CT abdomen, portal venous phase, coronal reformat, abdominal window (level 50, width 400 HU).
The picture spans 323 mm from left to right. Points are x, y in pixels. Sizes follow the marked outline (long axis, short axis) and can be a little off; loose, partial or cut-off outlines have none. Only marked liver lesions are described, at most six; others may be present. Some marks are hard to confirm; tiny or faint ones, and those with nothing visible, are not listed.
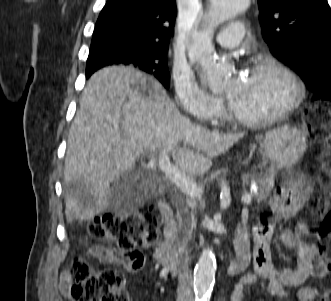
Description: Two focal liver lesions are marked on this plane. (1) 38 by 26 mm oval hypoattenuating lesion in the right lobe, at (79, 189). (2) Ovoid hypoattenuating lesion, 30 by 20 mm, mainly in the right lobe, abutting the liver capsule, at (144, 87). Lesion 1 is hypoattenuating to the liver parenchyma by about 45 HU (30 versus 75 HU).
Summary: Multiple liver lesions in the right lobe, up to 3.8 cm here.